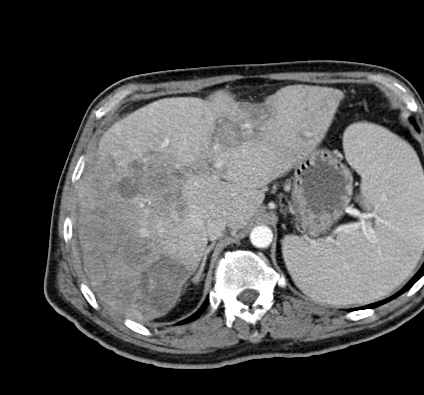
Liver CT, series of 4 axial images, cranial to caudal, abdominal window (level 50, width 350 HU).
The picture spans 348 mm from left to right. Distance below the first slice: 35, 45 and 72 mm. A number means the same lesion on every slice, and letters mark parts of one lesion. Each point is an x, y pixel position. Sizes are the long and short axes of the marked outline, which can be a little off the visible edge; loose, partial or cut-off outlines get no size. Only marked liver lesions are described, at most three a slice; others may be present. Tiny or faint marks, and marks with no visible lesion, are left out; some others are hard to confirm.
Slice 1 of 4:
This slice shows two marked areas that join into one lesion outside it. (1a) Large hypoattenuating part mainly in the right lobe, at (105, 236). (1b) Large lobulated hypoattenuating part in the left lobe, at (227, 133). Part 1a's attenuation is about 60 HU; the adjacent liver is about 95 HU. Its outline is notched, as when neighboring lesions touch.
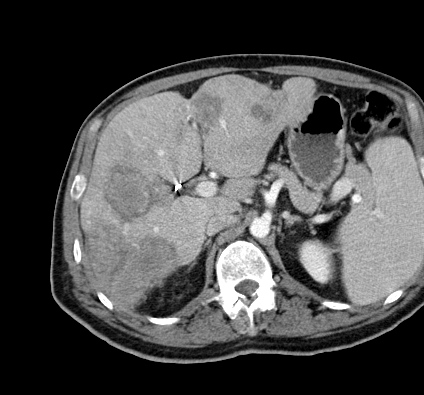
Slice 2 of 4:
This slice shows four marked areas, which belong to two liver lesions. (1a) 76 x 46 mm hypoattenuating part in the right lobe, at (125, 267). (1b) 50 x 41 mm hypoattenuating part in the right hepatic lobe, at (127, 190). (2) 34 x 25 mm oval hypoattenuating lesion mainly in the left lobe, at (206, 108). Part 1a's attenuation is about 65 HU; the adjacent liver is about 100 HU.
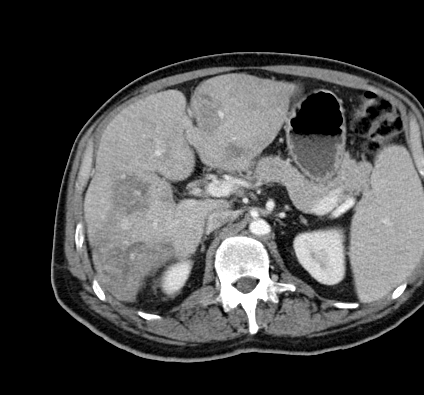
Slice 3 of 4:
This slice shows four marked areas, which belong to three liver lesions. (1a) Large lobulated hypoattenuating part in the right lobe, at (122, 267). (1b) 37 x 35 mm rounded hypoattenuating part in the right hepatic lobe, at (130, 193). (2) Ovoid hypoattenuating mass lesion, 33 x 22 mm, mainly in the left lobe, at (205, 109). Part 1a measures about 65 HU against about 100 HU in the liver around it. It could be a cluster of lesions or two adjacent lesions that have merged.
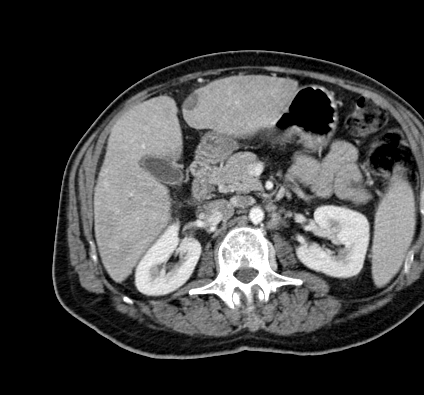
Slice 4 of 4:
(3) There is a hypoattenuating focal lesion in the liver, measuring about 14 x 11 mm. Its attenuation is about 50 HU; the adjacent liver is about 105 HU. Its margin is well defined. It lies at (190, 103).
Summary: Four marked liver lesions are seen on these slices in both lobes.